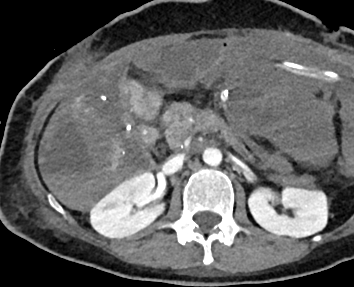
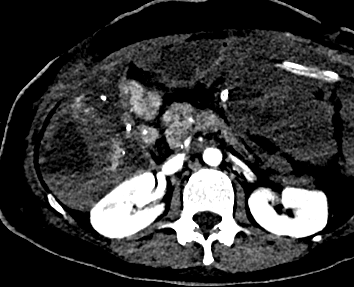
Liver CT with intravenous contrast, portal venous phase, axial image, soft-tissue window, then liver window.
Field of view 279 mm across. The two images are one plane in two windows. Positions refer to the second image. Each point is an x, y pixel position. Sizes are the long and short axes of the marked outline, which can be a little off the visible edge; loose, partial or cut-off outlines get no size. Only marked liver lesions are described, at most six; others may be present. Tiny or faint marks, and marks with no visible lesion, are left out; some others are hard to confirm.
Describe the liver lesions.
There is a large mass in the right liver lobe, subcapsular.
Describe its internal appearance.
It is partially enhancing, ranging from about 15 to 75 HU.
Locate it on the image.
It lies at (79, 163).